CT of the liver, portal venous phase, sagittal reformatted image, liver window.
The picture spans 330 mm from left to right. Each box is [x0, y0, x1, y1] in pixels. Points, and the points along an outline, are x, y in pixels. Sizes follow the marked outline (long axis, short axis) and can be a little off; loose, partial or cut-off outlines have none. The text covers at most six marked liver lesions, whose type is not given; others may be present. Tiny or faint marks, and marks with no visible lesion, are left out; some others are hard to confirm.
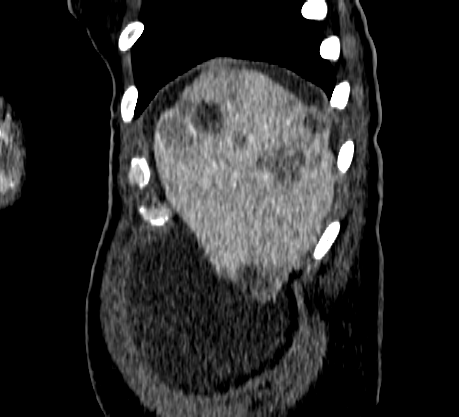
This plane shows at least five marked areas, which belong to at least four liver lesions. (1) Hypoattenuating lesion, in the right lobe, at (173, 129). This plane passes near its edge. (2) Hypoattenuating lesion in the right liver lobe, at (257, 284). (3a) 3.4 x 2.8 cm hypoattenuating part in the right liver lobe, outline 278,147 289,147 290,150 299,150 303,156 302,163 297,167 295,180 288,185 274,183 270,175 267,172 262,172 257,166 258,156 264,150 277,150. (3b) 2.0 x 1.7 cm rounded hypoattenuating, poorly enhancing part in the right hepatic lobe, toward the back, outline 311,109 319,109 325,117 327,127 324,133 313,135 312,133 309,133 309,131 304,127 303,122 305,114. (4) 1.0 x 1.0 cm hypoattenuating lesion in the right liver lobe, outline 235,134 242,134 245,136 246,141 243,146 235,146 233,141. Lesion 1 is hypoattenuating to the liver parenchyma by about 35 HU (65 versus 100 HU). It enhances only in part, measuring from about 20 to 90 HU. Its outline is notched, as when neighboring lesions touch.